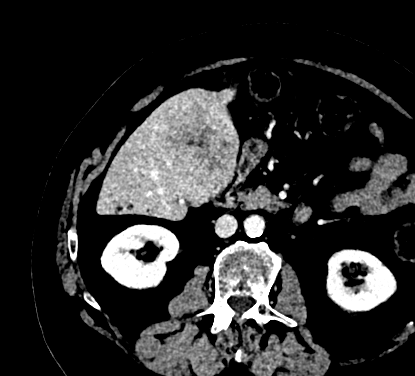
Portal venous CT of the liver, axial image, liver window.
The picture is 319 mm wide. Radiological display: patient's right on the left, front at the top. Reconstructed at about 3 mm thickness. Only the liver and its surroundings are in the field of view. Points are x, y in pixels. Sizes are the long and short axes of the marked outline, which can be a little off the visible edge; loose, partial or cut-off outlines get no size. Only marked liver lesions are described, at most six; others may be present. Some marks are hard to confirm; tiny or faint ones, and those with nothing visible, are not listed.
- Findings: Lobulated hypoattenuating mass in the liver. This slice passes near its lower end.
- Appearance: It is hypoattenuating to the liver parenchyma by about 20 HU (75 versus 95 HU). It may consist of adjoining lesions.
- Position: It lies at (197, 138).
- Impression: Lobulated hypoattenuating mass in the liver.